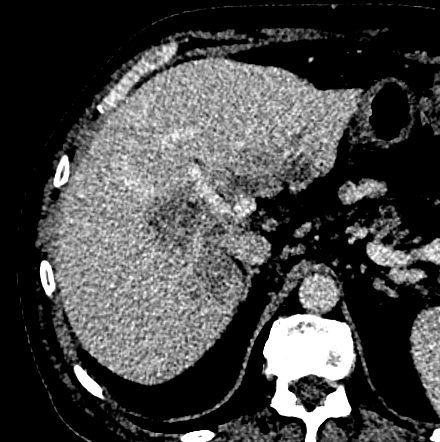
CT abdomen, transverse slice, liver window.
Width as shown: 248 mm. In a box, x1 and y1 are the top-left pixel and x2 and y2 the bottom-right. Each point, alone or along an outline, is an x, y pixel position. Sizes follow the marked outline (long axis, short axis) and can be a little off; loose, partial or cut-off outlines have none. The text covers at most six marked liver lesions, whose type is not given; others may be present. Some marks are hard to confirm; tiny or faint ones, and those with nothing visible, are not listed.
- Findings: One marked liver lesion appears as two separate parts on this slice. (1a) 69 x 44 mm hypoattenuating part mostly in the right hepatic lobe, outline 180,186 189,186 219,213 226,214 231,219 231,228 224,239 224,245 233,259 237,275 226,297 221,301 205,293 195,292 179,256 160,247 149,231 146,222 147,209 157,198 167,195. (1b) Large lobulated hypoattenuating part mostly in the left hepatic lobe, subcapsular, at (258, 174).
- Appearance: Part 1a's attenuation is about 70 HU; the adjacent liver is about 95 HU. It is heterogeneous, ranging from about 40 to 100 HU.